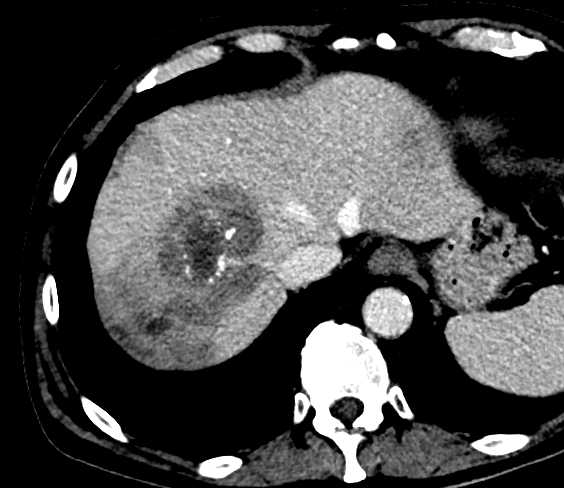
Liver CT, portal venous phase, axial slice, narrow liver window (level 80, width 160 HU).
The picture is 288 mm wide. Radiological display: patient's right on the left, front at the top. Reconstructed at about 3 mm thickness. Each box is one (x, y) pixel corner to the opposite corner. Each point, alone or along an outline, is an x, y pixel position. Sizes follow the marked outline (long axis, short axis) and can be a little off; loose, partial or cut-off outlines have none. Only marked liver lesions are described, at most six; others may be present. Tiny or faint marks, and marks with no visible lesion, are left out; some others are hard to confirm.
Large lobulated hypoattenuating mass lesion mostly in the right hepatic lobe. Its attenuation is about 65 HU; the adjacent liver is about 100 HU. It enhances only in part, measuring from about 35 to 90 HU. Its outline is notched, as when neighboring lesions touch. Location on the image: (206, 254).